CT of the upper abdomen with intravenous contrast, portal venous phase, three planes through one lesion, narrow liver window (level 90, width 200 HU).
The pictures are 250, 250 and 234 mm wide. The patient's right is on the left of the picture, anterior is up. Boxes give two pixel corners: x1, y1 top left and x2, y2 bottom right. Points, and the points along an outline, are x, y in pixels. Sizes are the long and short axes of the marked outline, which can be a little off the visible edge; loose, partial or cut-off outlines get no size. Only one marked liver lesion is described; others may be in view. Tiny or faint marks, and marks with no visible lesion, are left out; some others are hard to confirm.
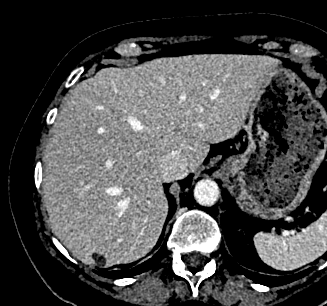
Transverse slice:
A hypoattenuating focal lesion is seen in the right liver lobe, posteriorly; it measures about 12 x 9 mm on this slice. It is hypoattenuating to the liver parenchyma by about 90 HU (15 versus 105 HU). It is well defined. Position: x1=92 y1=253 x2=105 y2=265.
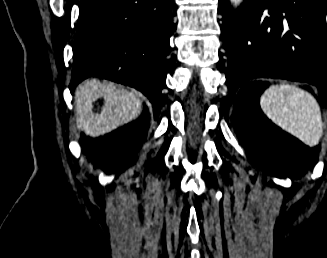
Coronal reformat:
14 x 9 mm. Location on the image: x1=92 y1=97 x2=104 y2=113.
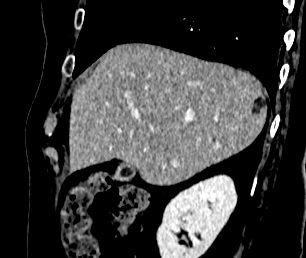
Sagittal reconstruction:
14 x 9 mm. It lies within x1=252 y1=97 x2=265 y2=113.
IMPRESSION: The lesion is 1.1 x 1.1 x 1.3 cm in extent (transverse x anteroposterior x craniocaudal), about 0.66 mL.